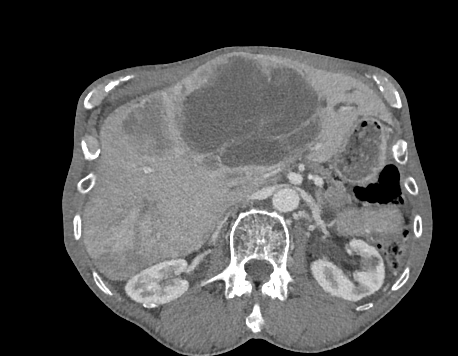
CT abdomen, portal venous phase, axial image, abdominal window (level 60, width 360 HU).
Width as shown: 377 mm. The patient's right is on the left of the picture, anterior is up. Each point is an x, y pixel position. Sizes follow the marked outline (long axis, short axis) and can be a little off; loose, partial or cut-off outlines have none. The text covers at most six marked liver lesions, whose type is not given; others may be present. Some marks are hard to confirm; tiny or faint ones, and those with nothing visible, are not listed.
There are three marked areas on this slice; they are parts of two liver lesions. (1a) 119 x 92 mm hypoattenuating part mainly in the left lobe, at (252, 111). (1b) 49 x 44 mm round hypoattenuating, poorly enhancing part mainly in the right lobe, at (146, 126). (2) Hypoattenuating focal lesion, in the right hepatic lobe, at (132, 259). Part 1a measures about 30 HU against about 95 HU in the liver around it.